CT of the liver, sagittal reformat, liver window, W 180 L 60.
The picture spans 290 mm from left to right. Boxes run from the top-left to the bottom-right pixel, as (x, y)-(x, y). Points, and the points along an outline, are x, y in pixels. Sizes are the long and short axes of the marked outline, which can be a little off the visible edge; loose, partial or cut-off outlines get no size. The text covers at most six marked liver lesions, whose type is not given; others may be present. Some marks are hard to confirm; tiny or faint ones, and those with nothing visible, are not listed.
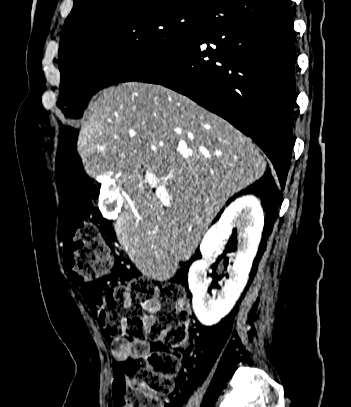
Findings: A hyperattenuating lesion is seen in the liver. It contains markedly hyperattenuating material (over 500 HU) at (103, 195). Location on the image: (109, 202).
IMPRESSION: Hyperattenuating lesion in the liver on this plane.